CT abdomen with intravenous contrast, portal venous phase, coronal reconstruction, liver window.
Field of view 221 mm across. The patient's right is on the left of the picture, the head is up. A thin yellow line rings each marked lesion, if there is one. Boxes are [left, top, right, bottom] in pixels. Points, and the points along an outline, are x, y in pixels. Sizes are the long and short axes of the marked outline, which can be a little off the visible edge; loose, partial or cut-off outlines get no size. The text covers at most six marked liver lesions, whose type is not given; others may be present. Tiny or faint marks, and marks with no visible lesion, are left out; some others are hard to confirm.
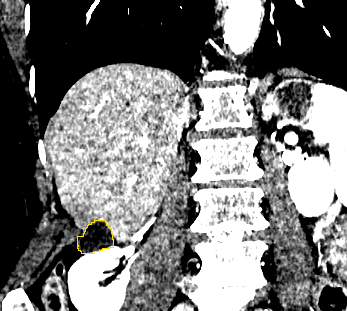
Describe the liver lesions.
Hypoattenuating lesion in the right hepatic lobe, about 24 x 20 mm.
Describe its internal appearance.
It is hypoattenuating to the liver parenchyma by about 145 HU (25 versus 170 HU). Its attenuation is heterogeneous.